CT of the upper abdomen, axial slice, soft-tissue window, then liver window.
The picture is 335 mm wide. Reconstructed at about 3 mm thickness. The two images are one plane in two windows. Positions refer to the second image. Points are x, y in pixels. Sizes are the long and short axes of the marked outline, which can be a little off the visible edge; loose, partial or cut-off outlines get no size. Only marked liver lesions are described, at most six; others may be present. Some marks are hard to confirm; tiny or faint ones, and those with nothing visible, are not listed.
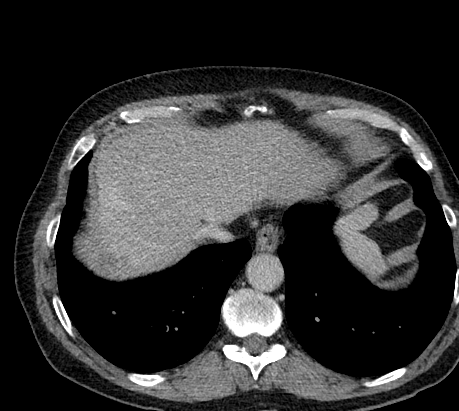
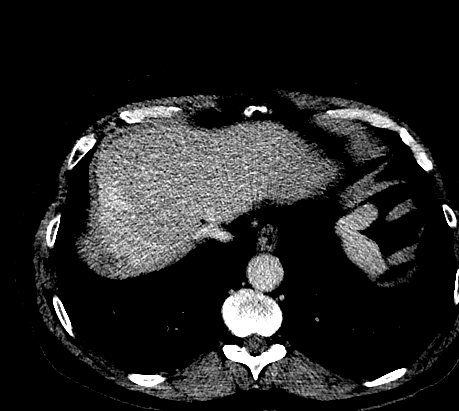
Findings: This slice shows a hypoattenuating lesion in the right hepatic lobe, toward the back, subcapsular. Its attenuation is about 50 HU; the adjacent liver is about 75 HU. It could be a cluster of lesions or two adjacent lesions that have merged. Location on the image: (106, 264).
Impression: Hypoattenuating lesion in the right hepatic lobe.